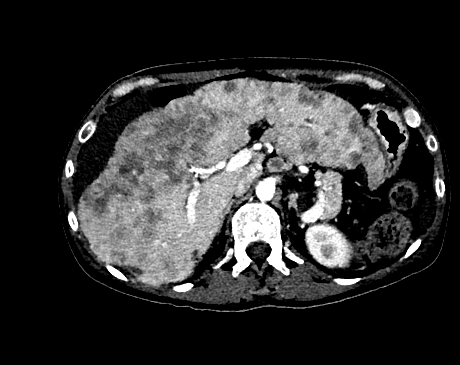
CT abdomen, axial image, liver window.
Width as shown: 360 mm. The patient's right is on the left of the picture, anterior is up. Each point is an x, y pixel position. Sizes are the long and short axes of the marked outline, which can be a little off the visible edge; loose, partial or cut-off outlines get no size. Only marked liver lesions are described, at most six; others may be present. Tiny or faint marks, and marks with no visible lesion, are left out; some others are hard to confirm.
On this image: There are at least eight marked areas on this slice; they are parts of at least six liver lesions. (1a) Large hypoattenuating part mainly in the right lobe, at (157, 153). (2a) Slightly hypoattenuating part, in the left hepatic lobe, at (369, 150). It is larger on the slices above. (3) Hypoattenuating focal lesion, 2.1 x 1.7 cm, in the left lobe, at (309, 95). (2b) Hypoattenuating part, mostly in the left hepatic lobe, at (309, 148). It is larger on the slices above. (4) 1.1 x 1.0 cm round hypoattenuating lesion in the left lobe, abutting the liver capsule, at (231, 86). (5) Ovoid hypoattenuating lesion, 1.0 x 0.7 cm, in the right hepatic lobe, posteriorly, at (118, 256). Part 1a measures about 80 HU against about 105 HU in the liver around it. It may consist of adjoining lesions.
IMPRESSION: Multiple liver lesions in both lobes. All are hypoattenuating to the liver.